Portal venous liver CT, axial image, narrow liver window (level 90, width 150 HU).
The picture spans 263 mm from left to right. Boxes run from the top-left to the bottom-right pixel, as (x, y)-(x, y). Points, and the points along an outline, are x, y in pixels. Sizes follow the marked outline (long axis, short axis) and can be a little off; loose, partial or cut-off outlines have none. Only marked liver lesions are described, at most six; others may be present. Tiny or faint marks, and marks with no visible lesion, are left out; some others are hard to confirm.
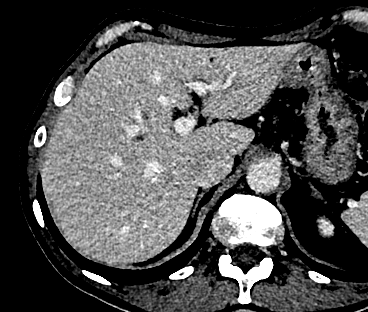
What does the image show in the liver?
This slice shows a hypoattenuating focal lesion in the left lobe, about 0.4 cm. At this size it is too small to characterize.
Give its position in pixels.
Location on the image: (209, 57)-(213, 61).